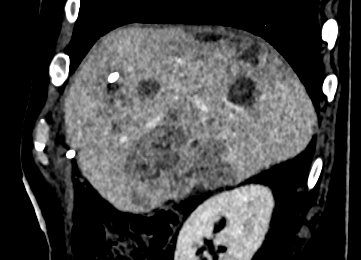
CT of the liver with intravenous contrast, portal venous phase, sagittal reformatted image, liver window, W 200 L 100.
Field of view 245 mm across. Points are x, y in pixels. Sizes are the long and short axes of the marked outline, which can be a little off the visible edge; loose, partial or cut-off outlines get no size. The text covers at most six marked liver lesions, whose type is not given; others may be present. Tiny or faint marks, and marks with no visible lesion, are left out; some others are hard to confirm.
Findings: There are five marked areas on this plane; they are parts of four liver lesions. (1a) Hypoattenuating part, 77 x 69 mm, in the right lobe, at (173, 159). (2) Large hypoattenuating lesion in the right lobe, subcapsular, at (242, 90). (1b) Round poorly enhancing, hypoattenuating part, 16 x 14 mm, in the right liver lobe, at (147, 89). (3) Hypoattenuating focal lesion in the right hepatic lobe, toward the front, at (117, 89). (4) Hypoattenuating focal lesion in the right hepatic lobe, toward the front, at (116, 127). Only its margin lies in this plane. Part 1a measures about 85 HU against about 115 HU in the liver around it. It shows heterogeneous contrast enhancement, from about 50 to 115 HU.
Impression: Multiple liver lesions in the right lobe. All are hypoattenuating to the liver.